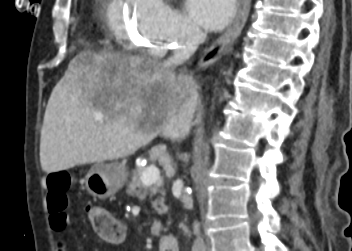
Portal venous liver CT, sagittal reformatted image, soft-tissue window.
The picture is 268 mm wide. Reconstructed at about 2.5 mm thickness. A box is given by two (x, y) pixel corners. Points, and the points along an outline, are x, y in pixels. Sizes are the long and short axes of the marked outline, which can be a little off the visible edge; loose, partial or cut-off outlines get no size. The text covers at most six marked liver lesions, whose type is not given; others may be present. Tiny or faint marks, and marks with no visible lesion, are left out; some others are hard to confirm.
{"findings": "Hypoattenuating mass mostly in the left hepatic lobe, about 95 by 58 mm.", "appearance": "It measures about 65 HU against about 110 HU in the liver around it. It is partially enhancing, ranging from about 35 to 95 HU.", "position": "(86, 51) (95, 54) (150, 55) (163, 70) (185, 77) (190, 84) (191, 96) (179, 112) (170, 116) (156, 132) (150, 134) (137, 132) (123, 121) (110, 120) (103, 113) (86, 107) (82, 103) (77, 88) (76, 72) (71, 66) (73, 60).", "impression": "Hypoattenuating mass mostly in the left hepatic lobe, 9.5 cm on this plane."}